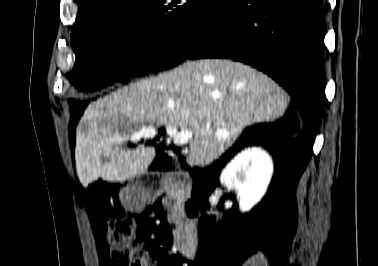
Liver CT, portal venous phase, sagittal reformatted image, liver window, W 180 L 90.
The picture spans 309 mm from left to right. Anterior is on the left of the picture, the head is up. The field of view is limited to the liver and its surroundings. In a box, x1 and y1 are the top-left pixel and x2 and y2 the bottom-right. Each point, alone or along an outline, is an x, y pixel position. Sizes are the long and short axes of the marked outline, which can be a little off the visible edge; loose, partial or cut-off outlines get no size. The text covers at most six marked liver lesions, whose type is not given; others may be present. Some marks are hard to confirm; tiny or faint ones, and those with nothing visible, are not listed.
There are three marked areas on this plane; they are parts of two liver lesions. (1a) Hypoattenuating part in the liver, at (117, 123). (1b) Hypoattenuating part, 1.2 x 1.0 cm, in the liver, outline 82,122 88,122 89,126 93,126 93,131 91,131 90,134 84,134 84,132 81,131. (2) 0.7 x 0.5 cm hypoattenuating focal lesion in the liver, outline 102,156 108,156 109,161 101,161. At this size, lesion 2 is too small to characterize. Part 1a's attenuation is about 90 HU; the adjacent liver is about 110 HU.